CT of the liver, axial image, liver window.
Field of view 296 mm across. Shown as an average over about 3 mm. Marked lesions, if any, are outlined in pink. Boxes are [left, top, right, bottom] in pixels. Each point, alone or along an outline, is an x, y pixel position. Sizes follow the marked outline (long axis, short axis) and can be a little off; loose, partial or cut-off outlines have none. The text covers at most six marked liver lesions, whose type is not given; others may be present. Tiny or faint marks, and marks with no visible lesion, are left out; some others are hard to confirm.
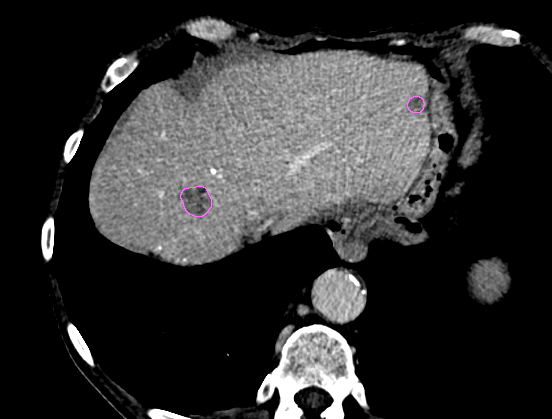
On this image: Two focal liver lesions are marked on this slice. (1) Round hypoattenuating lesion, 1.7 x 1.6 cm, in the liver, at (196, 200). (2) 0.8 cm hypoattenuating focal lesion in the left hepatic lobe, at (415, 104). Lesion 2 is too small to characterize. Lesion 1 is hypoattenuating to the liver parenchyma by about 30 HU (70 versus 100 HU).
Impression: Multiple liver lesions, up to 1.7 cm here.